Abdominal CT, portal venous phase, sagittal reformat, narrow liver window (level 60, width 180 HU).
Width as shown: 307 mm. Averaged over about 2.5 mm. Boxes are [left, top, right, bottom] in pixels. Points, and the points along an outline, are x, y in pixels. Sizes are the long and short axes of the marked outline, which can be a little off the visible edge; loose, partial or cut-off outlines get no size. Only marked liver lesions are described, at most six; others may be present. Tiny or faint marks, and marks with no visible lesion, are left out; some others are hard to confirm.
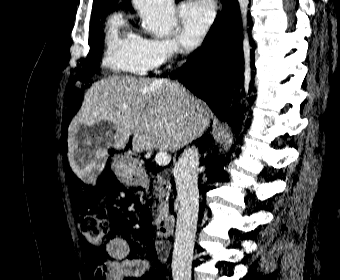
- Findings: This plane shows a poorly enhancing, hypoattenuating lesion in the left liver lobe, about 5.2 x 3.8 cm.
- Appearance: It is hypoattenuating to the liver parenchyma by about 40 HU (40 versus 80 HU).
- Position: Its outline runs through 100,121 108,121 114,125 115,128 114,144 106,149 104,160 99,166 96,167 87,166 84,168 78,168 72,162 70,145 74,134 75,126 77,124 91,125.
- Impression: Poorly enhancing, hypoattenuating lesion in the left liver lobe, up to 5.2 cm here.